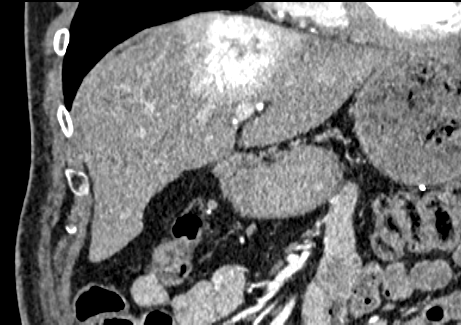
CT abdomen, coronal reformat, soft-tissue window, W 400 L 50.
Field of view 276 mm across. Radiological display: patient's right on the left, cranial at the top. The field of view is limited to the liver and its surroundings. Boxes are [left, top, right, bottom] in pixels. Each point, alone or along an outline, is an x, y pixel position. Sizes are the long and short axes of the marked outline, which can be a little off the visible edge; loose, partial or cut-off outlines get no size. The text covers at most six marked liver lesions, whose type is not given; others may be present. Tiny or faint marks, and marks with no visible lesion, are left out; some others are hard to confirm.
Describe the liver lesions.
A large hyperattenuating mass lesion is seen in the liver, subcapsular.
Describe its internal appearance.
It is hyperattenuating to the liver parenchyma by about 110 HU (200 versus 90 HU). Its attenuation is heterogeneous.
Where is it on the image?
Location on the image: (228, 53).